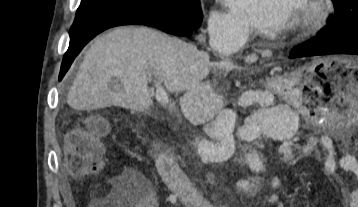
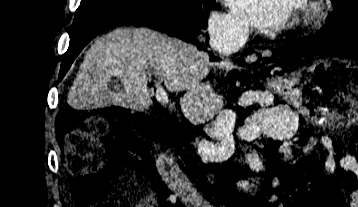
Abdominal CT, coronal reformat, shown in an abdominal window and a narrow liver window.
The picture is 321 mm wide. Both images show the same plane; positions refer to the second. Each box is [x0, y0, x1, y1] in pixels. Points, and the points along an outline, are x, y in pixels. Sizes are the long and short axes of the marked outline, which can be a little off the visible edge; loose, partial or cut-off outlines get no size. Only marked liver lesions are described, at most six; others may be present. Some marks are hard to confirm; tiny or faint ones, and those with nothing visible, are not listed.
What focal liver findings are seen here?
Hypoattenuating focal lesion in the right lobe, about 1.6 x 1.3 cm.
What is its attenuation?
Its attenuation is about 50 HU; the adjacent liver is about 85 HU.
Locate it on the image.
Outline: 112,76 116,76 120,79 123,87 120,92 116,93 109,89 108,81.